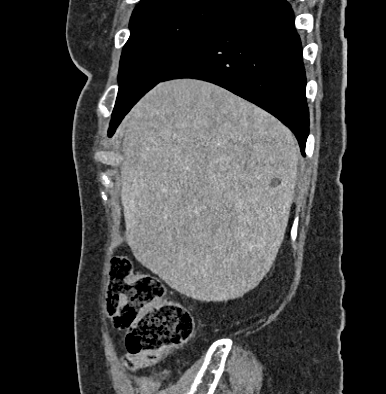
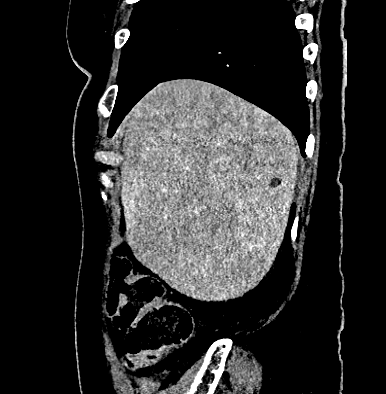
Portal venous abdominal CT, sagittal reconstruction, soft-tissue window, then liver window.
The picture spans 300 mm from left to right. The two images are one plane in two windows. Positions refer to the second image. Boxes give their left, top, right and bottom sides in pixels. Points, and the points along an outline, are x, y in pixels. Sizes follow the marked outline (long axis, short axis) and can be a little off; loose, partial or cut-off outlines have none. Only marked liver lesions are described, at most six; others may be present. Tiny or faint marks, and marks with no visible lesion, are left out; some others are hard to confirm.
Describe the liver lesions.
There is a hypoattenuating lesion in the right hepatic lobe, posteriorly, measuring about 9 x 6 mm. At this size it is too small to characterize.
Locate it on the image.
Its outline runs through (273, 178) (278, 178) (280, 182) (276, 185) (271, 185) (270, 181).